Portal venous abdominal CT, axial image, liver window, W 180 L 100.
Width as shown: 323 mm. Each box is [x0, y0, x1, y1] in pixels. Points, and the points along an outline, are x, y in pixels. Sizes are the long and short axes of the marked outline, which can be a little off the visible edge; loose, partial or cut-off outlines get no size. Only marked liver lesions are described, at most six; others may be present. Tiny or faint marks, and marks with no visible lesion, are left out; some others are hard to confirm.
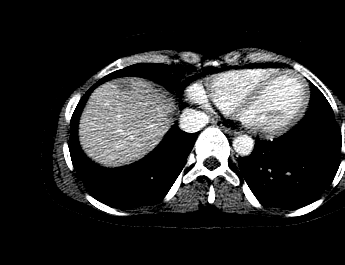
There is a hypoattenuating lesion in the right hepatic lobe, toward the front. Its attenuation is about 80 HU; the adjacent liver is about 115 HU. Position: (123, 86).